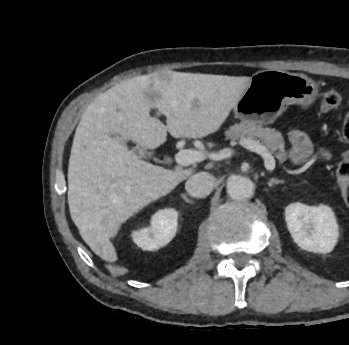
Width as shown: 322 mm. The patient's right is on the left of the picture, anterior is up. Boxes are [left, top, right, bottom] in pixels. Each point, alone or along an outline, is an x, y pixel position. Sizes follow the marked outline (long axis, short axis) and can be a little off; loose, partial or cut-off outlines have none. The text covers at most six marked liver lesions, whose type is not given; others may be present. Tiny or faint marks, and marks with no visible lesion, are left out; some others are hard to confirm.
Abdominal CT, portal venous phase, axial slice, abdominal window (level 50, width 400 HU).
Description: This slice shows at least two marked liver lesions. (1) Ovoid hypoattenuating mass lesion, in the liver, at (153, 94). This slice passes near its lower end. (2) 1.1 x 1.0 cm rounded hypoattenuating lesion in the left lobe, outline 194,98 196,98 200,103 200,107 198,109 191,108 191,101. Lesion 1 measures about 80 HU against about 110 HU in the liver around it. It enhances unevenly, from about 50 to 115 HU.
Summary: Multiple liver lesions.